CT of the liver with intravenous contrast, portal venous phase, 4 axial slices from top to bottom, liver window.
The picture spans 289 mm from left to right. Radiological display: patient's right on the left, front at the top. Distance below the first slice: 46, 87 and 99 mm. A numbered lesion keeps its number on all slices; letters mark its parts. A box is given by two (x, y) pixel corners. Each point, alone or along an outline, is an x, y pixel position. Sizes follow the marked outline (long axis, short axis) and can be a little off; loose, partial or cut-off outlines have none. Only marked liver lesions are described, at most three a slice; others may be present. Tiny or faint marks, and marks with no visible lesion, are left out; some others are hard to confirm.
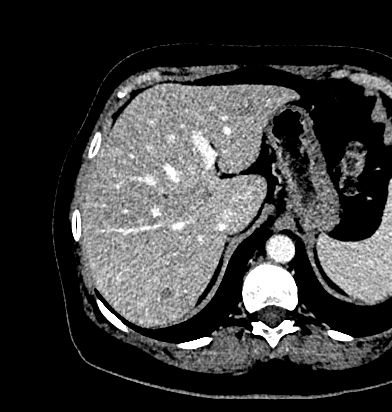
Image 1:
(1) This slice shows a hypoattenuating lesion in the right liver lobe, toward the back, about 9 mm. At this size it is too small to characterize. Location on the image: (161, 289)-(172, 298).
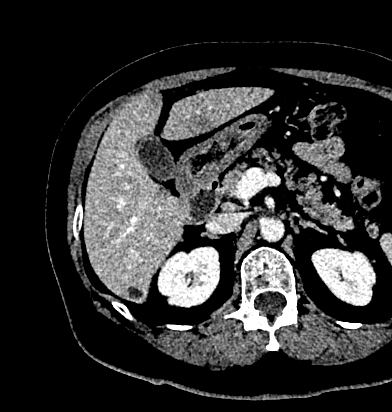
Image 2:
This slice shows two marked liver lesions. (2) Hypoattenuating focal lesion in the liver, at (201, 123). (3) 12 x 9 mm oval hypoattenuating lesion in the right liver lobe, toward the back, within (128, 287)-(142, 299). Lesion 2's attenuation is about 55 HU; the adjacent liver is about 80 HU.
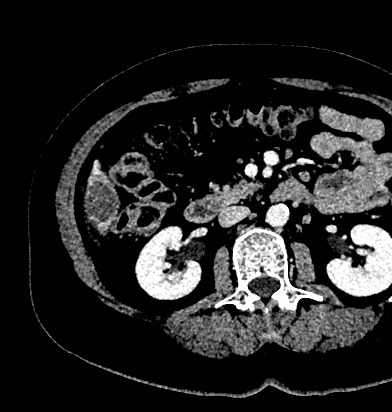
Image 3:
(4) There is a lesion in the right hepatic lobe, measuring about 30 x 26 mm. It lies within (84, 182)-(118, 221).
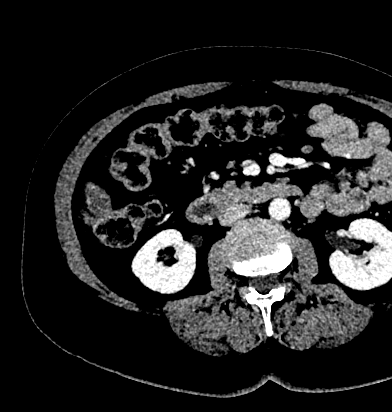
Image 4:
(4) This slice shows a lesion in the right hepatic lobe. Location on the image: (97, 201).
Summary: Four marked liver lesions are seen on these slices.